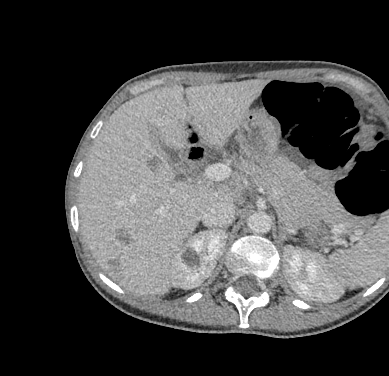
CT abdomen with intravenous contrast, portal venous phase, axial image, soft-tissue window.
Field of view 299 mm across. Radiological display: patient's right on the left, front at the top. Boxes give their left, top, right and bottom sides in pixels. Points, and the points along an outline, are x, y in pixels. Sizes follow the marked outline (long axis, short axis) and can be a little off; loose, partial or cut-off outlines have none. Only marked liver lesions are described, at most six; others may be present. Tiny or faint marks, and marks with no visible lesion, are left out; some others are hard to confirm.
This slice shows at least three marked liver lesions. (1) 14 by 10 mm oval poorly enhancing, hypoattenuating lesion in the right lobe, toward the back, within left=116, top=229, right=131, bottom=244. (2) Rounded poorly enhancing, hypoattenuating focal lesion, 12 by 12 mm, in the right liver lobe, within left=147, top=156, right=161, bottom=171. (3) Round hypoattenuating lesion, 11 by 10 mm, in the right hepatic lobe, posteriorly, within left=108, top=259, right=120, bottom=272. Lesion 1 measures about 55 HU against about 105 HU in the liver around it.